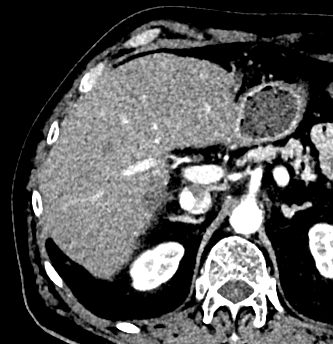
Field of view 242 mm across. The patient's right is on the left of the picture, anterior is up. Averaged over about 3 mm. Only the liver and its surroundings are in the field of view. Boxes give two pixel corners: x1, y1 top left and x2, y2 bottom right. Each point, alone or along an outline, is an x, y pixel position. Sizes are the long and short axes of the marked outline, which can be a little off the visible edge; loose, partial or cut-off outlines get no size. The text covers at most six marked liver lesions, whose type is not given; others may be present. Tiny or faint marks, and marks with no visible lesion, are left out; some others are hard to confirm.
Liver CT, axial image, narrow liver window (level 50, width 200 HU).
There is a hypoattenuating lesion in the right hepatic lobe. It is larger on the slices above. It is hypoattenuating to the liver parenchyma by about 25 HU (35 versus 60 HU). It lies at (150, 198).